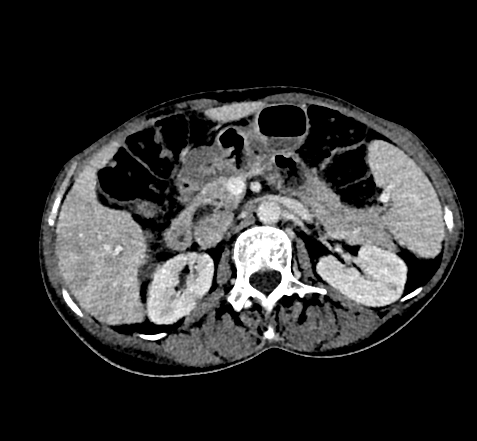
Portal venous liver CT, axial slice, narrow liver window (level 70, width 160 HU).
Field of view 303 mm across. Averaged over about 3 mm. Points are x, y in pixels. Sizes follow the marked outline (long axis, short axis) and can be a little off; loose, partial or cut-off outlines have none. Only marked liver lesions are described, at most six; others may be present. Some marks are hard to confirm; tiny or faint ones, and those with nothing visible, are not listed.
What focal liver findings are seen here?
A hypoattenuating lesion is seen in the right liver lobe. It is larger on the slices above.
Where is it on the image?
Location on the image: (144, 270).